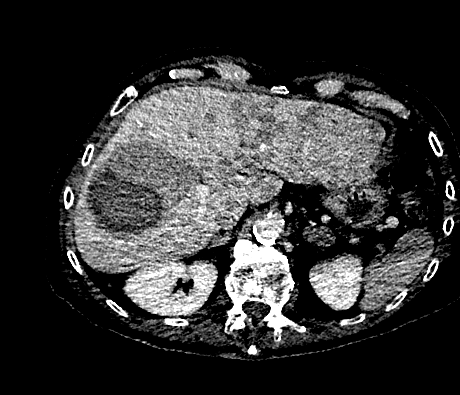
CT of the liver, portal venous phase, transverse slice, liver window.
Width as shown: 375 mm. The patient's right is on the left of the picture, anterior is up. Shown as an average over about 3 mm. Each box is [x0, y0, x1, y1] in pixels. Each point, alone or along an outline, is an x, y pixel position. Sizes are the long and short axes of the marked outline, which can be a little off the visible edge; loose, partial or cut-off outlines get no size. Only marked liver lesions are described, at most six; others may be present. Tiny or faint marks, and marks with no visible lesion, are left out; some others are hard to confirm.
This slice shows at least five marked areas, which belong to at least four liver lesions. (1) Hypoattenuating mass lesion, 9.2 x 7.4 cm, mostly in the right hepatic lobe, outline 137,141 147,141 184,160 195,171 197,176 196,181 180,196 175,196 172,192 165,189 159,190 163,198 163,212 156,225 136,233 110,231 97,224 89,208 87,202 88,186 95,171 113,155 119,144. (2a) Hypoattenuating part in the left liver lobe, at (256, 125). (2b) Hypoattenuating part, 1.6 x 1.0 cm, in the left liver lobe, outline 312,105 320,107 317,114 311,118 304,119 308,107. (3) 0.7 cm hypoattenuating lesion in the left hepatic lobe, outline 207,114 212,114 214,118 212,120 207,119 206,118. (4) Hypoattenuating lesion in the liver, at (191, 133). It is larger on the slices above. At this size, lesion 3 is too small to characterize. Lesion 1 is hypoattenuating to the liver parenchyma by about 40 HU (70 versus 110 HU).